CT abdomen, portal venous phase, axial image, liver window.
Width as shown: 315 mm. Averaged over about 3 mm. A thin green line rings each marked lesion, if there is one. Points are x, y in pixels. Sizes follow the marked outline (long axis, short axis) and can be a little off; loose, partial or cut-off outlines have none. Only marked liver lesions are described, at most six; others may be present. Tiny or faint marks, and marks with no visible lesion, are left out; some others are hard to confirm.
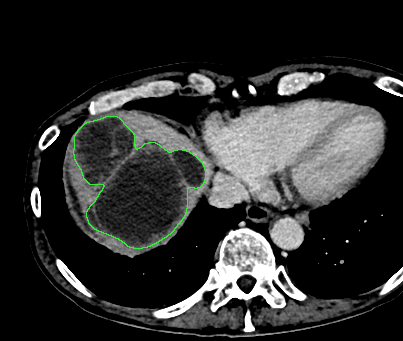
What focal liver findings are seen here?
Lobulated hypoattenuating lesion mainly in the right lobe, about 108 x 96 mm overall.
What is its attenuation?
It is hypoattenuating to the liver parenchyma by about 50 HU (30 versus 80 HU). It could be a cluster of lesions or two adjacent lesions that have merged.